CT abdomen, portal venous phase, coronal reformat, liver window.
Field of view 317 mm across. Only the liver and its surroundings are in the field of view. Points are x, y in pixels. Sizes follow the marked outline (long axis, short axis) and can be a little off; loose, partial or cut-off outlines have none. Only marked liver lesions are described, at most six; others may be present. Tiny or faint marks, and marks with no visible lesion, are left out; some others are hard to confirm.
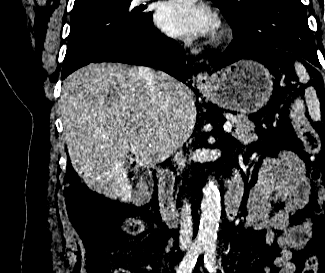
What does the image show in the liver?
There is a faintly hypoattenuating lesion mostly in the right hepatic lobe.
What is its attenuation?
Its attenuation is about 65 HU; the adjacent liver is about 75 HU. It could be a cluster of lesions or two adjacent lesions that have merged.
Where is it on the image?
Position: (112, 93).